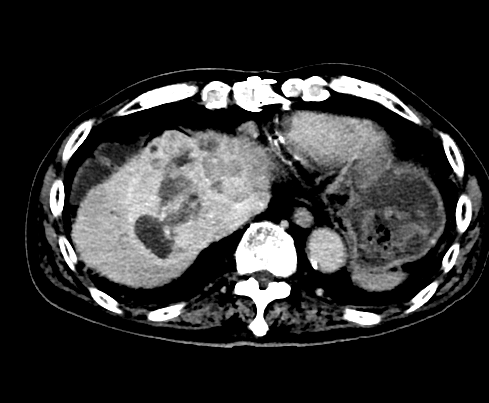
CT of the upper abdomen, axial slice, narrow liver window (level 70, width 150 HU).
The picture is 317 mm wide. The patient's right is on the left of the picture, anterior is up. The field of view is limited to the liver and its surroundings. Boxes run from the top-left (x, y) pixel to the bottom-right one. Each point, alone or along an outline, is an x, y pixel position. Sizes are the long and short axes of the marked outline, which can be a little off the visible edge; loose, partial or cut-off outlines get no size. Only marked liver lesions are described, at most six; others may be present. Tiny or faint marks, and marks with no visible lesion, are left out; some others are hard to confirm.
Description: This slice shows a large hypoattenuating mass mostly in the right hepatic lobe. It is hypoattenuating to the liver parenchyma by about 20 HU (80 versus 100 HU). It is heterogeneous, ranging from about 25 to 110 HU. It could be a cluster of lesions or two adjacent lesions that have merged. Location on the image: (190, 172).
IMPRESSION: Large hypoattenuating mass mostly in the right hepatic lobe.